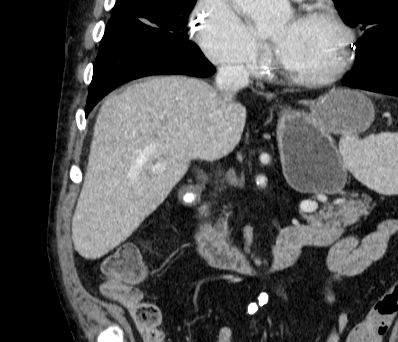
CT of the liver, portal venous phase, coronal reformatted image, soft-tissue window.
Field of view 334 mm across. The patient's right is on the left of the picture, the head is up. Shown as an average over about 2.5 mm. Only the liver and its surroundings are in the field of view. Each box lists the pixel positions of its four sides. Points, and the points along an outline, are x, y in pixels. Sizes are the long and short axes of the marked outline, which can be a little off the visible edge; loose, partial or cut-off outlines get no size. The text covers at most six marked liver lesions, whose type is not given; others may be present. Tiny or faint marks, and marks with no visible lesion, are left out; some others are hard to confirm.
Findings: Hypoattenuating, poorly enhancing mass in the left hepatic lobe, about 5.5 x 3.6 cm. It measures about 50 HU against about 110 HU in the liver around it. Position: left=309, top=90, right=374, bottom=132.
Impression: Hypoattenuating, poorly enhancing mass, 5.5 cm, in the left hepatic lobe.